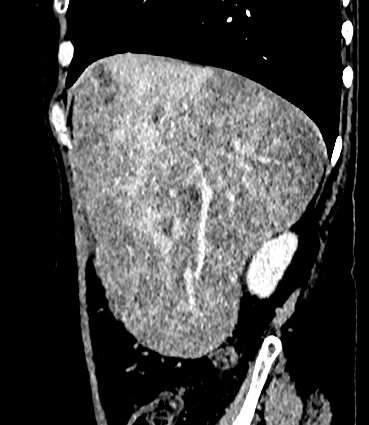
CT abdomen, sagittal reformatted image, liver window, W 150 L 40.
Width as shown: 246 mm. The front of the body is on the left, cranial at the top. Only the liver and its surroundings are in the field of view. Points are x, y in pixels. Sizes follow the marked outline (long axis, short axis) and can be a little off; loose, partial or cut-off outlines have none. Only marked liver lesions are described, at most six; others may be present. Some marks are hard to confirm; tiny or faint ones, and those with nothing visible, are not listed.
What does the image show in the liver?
There are at least five marked areas on this plane; they are parts of at least four liver lesions. (1a) Large part in the right hepatic lobe, at (178, 197). (2) Large hypoattenuating lesion in the liver, at (99, 96). (1b) Large hypoattenuating part in the right lobe, abutting the liver capsule, at (308, 154). (3) Lesion in the right liver lobe, at (217, 86). (4) 12 x 7 mm oval hypoattenuating focal lesion in the right liver lobe, at (157, 111).